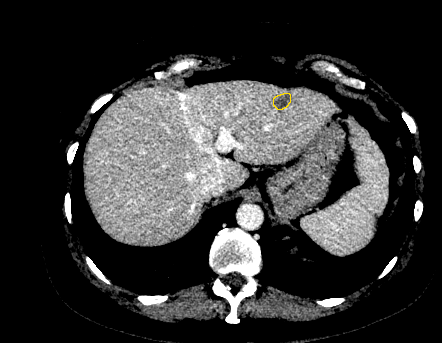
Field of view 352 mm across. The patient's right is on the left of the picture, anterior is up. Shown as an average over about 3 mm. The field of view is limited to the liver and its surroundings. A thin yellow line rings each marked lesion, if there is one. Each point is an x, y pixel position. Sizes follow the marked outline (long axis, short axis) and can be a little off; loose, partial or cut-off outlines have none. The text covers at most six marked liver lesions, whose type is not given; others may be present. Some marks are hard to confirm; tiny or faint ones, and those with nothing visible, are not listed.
Portal venous liver CT, transverse slice, liver window.
An oval hypoattenuating lesion is seen in the left lobe; it measures about 14 by 10 mm on this slice. Its attenuation is about 65 HU; the adjacent liver is about 110 HU.